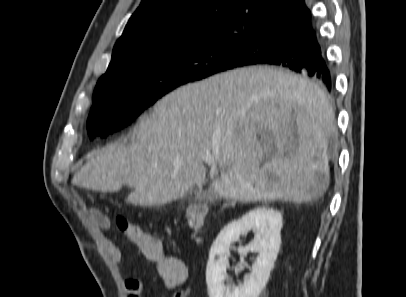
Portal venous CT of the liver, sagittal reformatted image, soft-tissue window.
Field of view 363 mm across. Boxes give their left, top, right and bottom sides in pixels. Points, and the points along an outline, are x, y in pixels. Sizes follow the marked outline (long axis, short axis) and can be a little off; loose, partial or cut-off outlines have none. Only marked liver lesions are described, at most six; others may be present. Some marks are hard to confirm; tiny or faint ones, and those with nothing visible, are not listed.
FINDINGS: Large hypoattenuating lesion in the right hepatic lobe. It is hypoattenuating to the liver parenchyma by about 25 HU (70 versus 95 HU). Position: (275, 153).
Impression: Large hypoattenuating lesion in the right hepatic lobe.